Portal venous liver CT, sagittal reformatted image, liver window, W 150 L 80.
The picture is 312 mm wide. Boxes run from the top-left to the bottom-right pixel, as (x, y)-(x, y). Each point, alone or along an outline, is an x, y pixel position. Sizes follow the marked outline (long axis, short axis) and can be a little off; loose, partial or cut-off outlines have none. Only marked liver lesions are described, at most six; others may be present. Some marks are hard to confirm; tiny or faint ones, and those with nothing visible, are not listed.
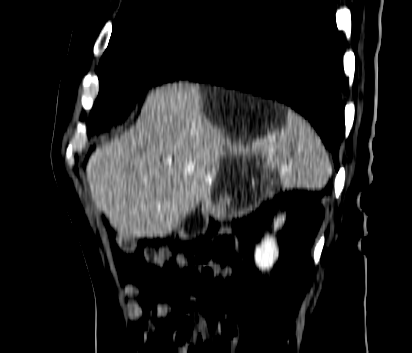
On this image: This plane shows two marked areas that join into one lesion outside it. (1a) 70 x 38 mm hypoattenuating part in the right liver lobe, outline (201, 86) (224, 86) (233, 92) (243, 92) (244, 96) (250, 96) (251, 99) (275, 102) (276, 106) (285, 109) (285, 124) (280, 131) (270, 131) (265, 138) (256, 138) (250, 144) (234, 144) (223, 138) (215, 125) (204, 118). (1b) Poorly enhancing, hypoattenuating part, 55 x 46 mm, in the right liver lobe, subcapsular, outline (222, 155) (259, 155) (269, 168) (275, 168) (278, 172) (281, 187) (275, 194) (262, 200) (258, 207) (227, 217) (224, 208) (214, 204) (211, 197). Part 1a is hypoattenuating to the liver parenchyma by about 60 HU (25 versus 85 HU).